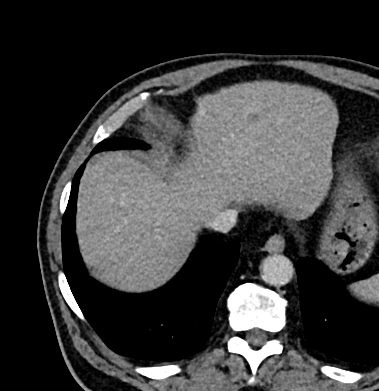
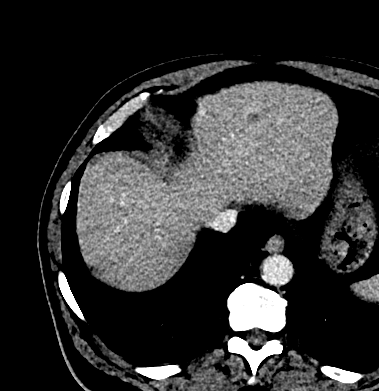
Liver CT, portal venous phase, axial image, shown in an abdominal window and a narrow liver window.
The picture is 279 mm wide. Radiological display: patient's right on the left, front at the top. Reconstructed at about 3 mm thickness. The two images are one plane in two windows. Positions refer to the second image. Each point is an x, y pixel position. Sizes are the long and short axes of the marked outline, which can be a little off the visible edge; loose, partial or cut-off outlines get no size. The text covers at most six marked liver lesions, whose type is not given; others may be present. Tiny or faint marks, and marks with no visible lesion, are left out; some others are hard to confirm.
There is a hypoattenuating lesion in the left liver lobe. It is larger on the slices below. It lies at (252, 117).